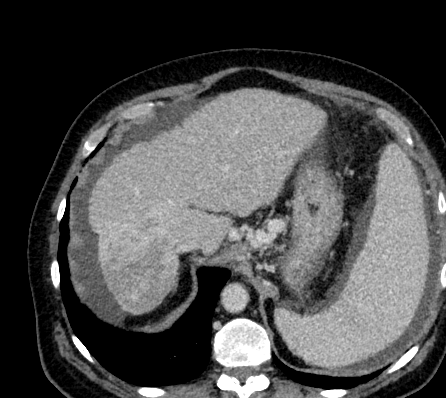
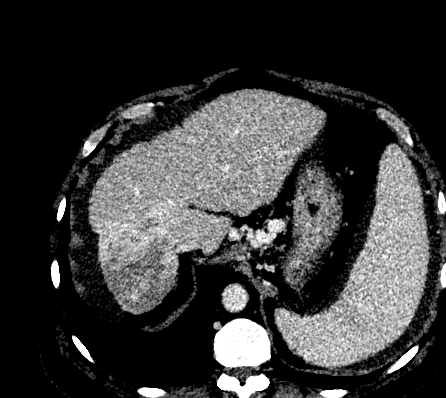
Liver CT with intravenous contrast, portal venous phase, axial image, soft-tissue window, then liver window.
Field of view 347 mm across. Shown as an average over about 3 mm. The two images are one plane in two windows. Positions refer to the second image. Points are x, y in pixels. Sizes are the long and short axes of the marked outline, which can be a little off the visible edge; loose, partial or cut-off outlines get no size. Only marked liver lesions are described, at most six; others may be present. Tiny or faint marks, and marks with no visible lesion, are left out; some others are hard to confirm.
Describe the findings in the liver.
Hypoattenuating mass mostly in the right hepatic lobe.
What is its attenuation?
It measures about 90 HU against about 115 HU in the liver around it.
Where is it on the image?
Position: (141, 273).